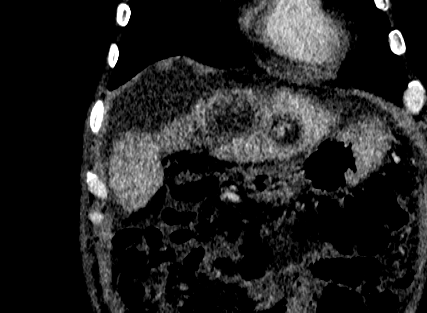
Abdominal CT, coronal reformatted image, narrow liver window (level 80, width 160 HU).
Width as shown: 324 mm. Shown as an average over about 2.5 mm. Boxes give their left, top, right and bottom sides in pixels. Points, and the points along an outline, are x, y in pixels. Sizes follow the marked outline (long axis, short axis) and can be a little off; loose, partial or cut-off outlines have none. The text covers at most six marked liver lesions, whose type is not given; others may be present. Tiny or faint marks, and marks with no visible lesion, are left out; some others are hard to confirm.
This plane shows two marked liver lesions. (1) 48 x 38 mm hypoattenuating mass lesion in the left liver lobe, outline (223, 91) (245, 92) (249, 96) (254, 108) (255, 119) (249, 135) (237, 136) (236, 138) (233, 138) (225, 144) (212, 145) (204, 139) (203, 136) (205, 132) (205, 115) (207, 108) (210, 106) (216, 96). (2) 28 x 25 mm round hypoattenuating lesion in the left lobe, outline (284, 113) (288, 113) (289, 115) (295, 117) (301, 127) (299, 142) (295, 145) (288, 145) (287, 147) (281, 147) (280, 145) (276, 144) (267, 132) (268, 124) (273, 117) (283, 115). Lesion 1 is hypoattenuating to the liver parenchyma by about 35 HU (30 versus 65 HU).